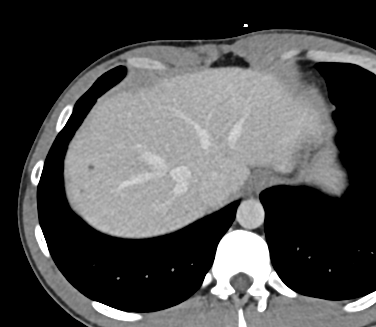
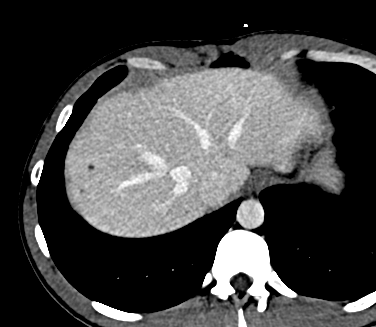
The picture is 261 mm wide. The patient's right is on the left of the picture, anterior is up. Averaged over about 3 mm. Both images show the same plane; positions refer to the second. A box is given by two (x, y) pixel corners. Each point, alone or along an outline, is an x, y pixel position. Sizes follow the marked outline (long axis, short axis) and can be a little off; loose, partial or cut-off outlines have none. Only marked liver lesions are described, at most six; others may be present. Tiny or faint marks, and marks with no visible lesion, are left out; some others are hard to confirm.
CT of the liver, portal venous phase, axial slice, shown in an abdominal window and a narrow liver window.
A hypoattenuating lesion is seen in the right lobe; it measures about 5 mm on this slice. It is too small to characterize. It lies within (88, 164)-(94, 170).